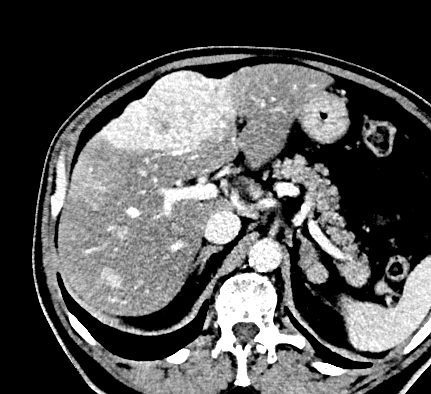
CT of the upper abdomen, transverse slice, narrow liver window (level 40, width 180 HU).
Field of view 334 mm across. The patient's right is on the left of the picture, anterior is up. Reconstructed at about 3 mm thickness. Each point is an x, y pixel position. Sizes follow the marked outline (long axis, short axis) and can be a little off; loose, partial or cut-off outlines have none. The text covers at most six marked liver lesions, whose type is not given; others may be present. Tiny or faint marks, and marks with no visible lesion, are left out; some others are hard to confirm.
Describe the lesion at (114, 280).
Hyperattenuating focal lesion in the right liver lobe, posteriorly, about 17 x 8 mm. It measures about 105 HU against about 55 HU in the liver around it.
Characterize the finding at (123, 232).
Hyperattenuating lesion in the right lobe, about 8 mm.
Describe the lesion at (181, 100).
Hyperattenuating lesion mostly in the left hepatic lobe, subcapsular.